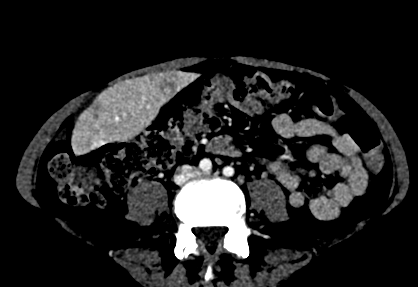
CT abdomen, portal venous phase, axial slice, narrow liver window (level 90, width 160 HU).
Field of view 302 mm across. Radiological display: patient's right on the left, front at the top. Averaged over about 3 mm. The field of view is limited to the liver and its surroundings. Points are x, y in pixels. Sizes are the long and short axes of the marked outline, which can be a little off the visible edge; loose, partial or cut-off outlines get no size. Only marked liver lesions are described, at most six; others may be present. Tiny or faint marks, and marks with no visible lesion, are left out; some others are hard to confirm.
Two marked liver lesions are seen on this slice. (1) Hypoattenuating lesion in the liver, at (167, 84). This slice passes near its lower end. (2) Ovoid hypoattenuating lesion, 11 x 7 mm, in the right hepatic lobe, at (96, 111). Lesion 1 is hypoattenuating to the liver parenchyma by about 20 HU (80 versus 100 HU).